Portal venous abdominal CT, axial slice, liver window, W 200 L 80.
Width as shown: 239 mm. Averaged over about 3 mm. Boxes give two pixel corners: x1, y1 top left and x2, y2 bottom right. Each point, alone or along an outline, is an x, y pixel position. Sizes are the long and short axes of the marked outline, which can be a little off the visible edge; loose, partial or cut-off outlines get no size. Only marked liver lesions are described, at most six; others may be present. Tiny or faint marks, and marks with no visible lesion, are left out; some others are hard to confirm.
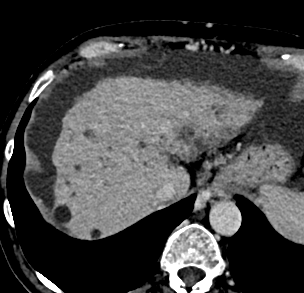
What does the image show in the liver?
At least six marked liver lesions are seen on this slice. (1) Hypoattenuating mass, 31 x 24 mm, mostly in the left hepatic lobe, outline 187,123 192,124 210,141 202,149 193,154 181,151 177,146 171,142 170,139 175,128. (2) 15 x 14 mm hypoattenuating lesion in the right liver lobe, posteriorly, outline 58,206 65,206 69,210 70,218 67,222 58,223 54,219 53,213 55,208. (3) Oval hypoattenuating, poorly enhancing lesion, in the right liver lobe, at (89, 134). This slice passes near its lower end. (4) Hypoattenuating lesion, 8 mm, in the right lobe, posteriorly, subcapsular, outline 94,229 97,229 100,232 100,234 96,237 92,236 91,234 92,230. (5) Hypoattenuating focal lesion, 4 mm, in the right lobe, within x1=75 y1=165 x2=79 y2=169. (6) 3 mm hypoattenuating focal lesion in the right lobe, outline 67,181 69,183 66,183. At this size, lesions 4, 5 and 6 are too small to characterize.
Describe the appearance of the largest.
Lesion 1 is hypoattenuating to the liver parenchyma by about 25 HU (60 versus 85 HU). It is partially enhancing, ranging from about 30 to 90 HU.